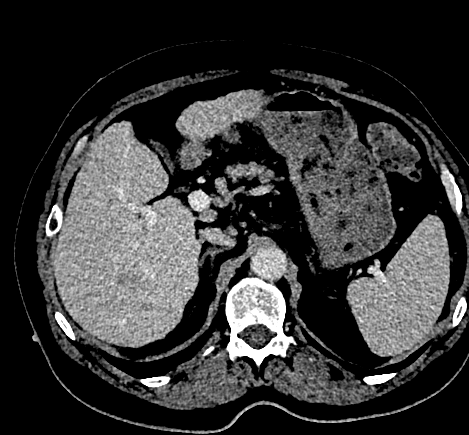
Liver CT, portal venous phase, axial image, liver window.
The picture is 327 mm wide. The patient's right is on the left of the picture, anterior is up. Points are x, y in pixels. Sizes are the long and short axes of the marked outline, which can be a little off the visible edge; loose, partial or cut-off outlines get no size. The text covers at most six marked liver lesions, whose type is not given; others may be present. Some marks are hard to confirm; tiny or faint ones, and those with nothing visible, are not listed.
Findings: There is an ovoid hypoattenuating focal lesion in the right liver lobe, posteriorly, measuring about 15 x 9 mm. It measures about 70 HU against about 95 HU in the liver around it. It lies at (130, 278).
Conclusion: Ovoid hypoattenuating focal lesion in the right liver lobe, 1.5 cm on this slice.